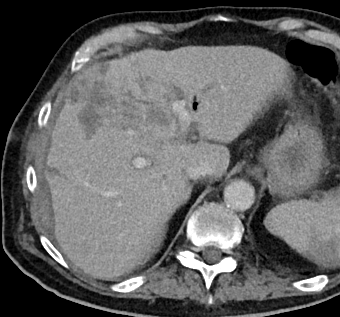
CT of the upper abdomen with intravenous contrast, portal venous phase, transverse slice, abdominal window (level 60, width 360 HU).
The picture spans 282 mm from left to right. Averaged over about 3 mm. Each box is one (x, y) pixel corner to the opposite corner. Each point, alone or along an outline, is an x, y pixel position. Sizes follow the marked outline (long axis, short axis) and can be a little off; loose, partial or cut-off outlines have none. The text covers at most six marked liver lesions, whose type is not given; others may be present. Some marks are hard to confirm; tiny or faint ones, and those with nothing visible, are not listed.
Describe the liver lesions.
Two focal liver lesions are marked on this slice. (1) Large hypoattenuating lesion mainly in the right lobe, at (100, 104). (2) Hypoattenuating, poorly enhancing focal lesion, in the right hepatic lobe, at (52, 172).
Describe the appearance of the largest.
Lesion 1 is hypoattenuating to the liver parenchyma by about 25 HU (65 versus 90 HU). Its outline is notched, as when neighboring lesions touch.